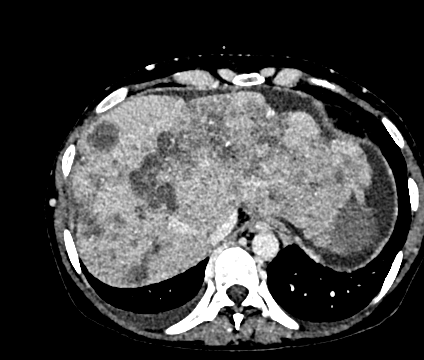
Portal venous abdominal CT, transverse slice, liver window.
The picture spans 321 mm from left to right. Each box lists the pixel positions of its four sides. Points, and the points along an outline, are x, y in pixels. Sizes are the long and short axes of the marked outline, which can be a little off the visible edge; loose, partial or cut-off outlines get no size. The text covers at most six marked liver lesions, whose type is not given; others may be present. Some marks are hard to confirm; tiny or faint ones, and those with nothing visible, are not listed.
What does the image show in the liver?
There are at least eight marked areas on this slice; they are parts of at least three liver lesions. (1a) Large hypoattenuating part, in the liver, at (253, 145). (1b) Poorly enhancing, hypoattenuating part, 46 by 17 mm overall, in the right liver lobe, toward the back, abutting the liver capsule, outline (154, 237) (163, 239) (168, 244) (157, 255) (153, 256) (149, 260) (149, 279) (145, 283) (139, 285) (129, 285) (123, 283) (122, 276) (146, 255) (149, 249) (151, 239). (2) 25 by 22 mm round hypoattenuating, poorly enhancing focal lesion in the right hepatic lobe, within left=87, top=121, right=118, bottom=150. (1c) Poorly enhancing, hypoattenuating part, 24 by 18 mm, in the right hepatic lobe, within left=79, top=210, right=104, bottom=237. (1d) 12 by 10 mm hypoattenuating part in the right liver lobe, within left=109, top=214, right=124, bottom=226. (1e) Mildly hypoattenuating part in the left hepatic lobe, at (317, 142).
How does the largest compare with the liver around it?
Part 1a measures about 75 HU against about 100 HU in the liver around it. It enhances unevenly, from about 40 to 105 HU. It may consist of adjoining lesions.